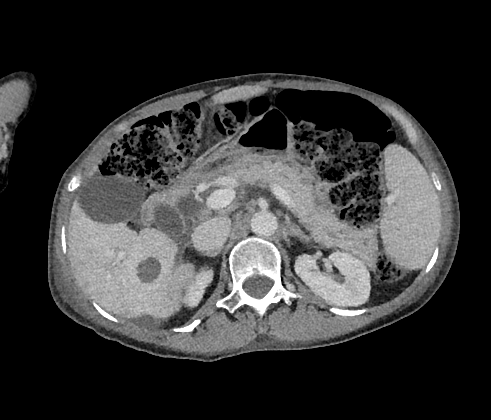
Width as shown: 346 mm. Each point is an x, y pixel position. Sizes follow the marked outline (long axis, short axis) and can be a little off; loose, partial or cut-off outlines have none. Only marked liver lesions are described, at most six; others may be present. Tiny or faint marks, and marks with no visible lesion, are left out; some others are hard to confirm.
CT of the liver, portal venous phase, axial slice, soft-tissue window, W 350 L 50.
This slice shows a hypoattenuating lesion in the right liver lobe, toward the back, about 19 x 17 mm. It is hypoattenuating to the liver parenchyma by about 80 HU (30 versus 110 HU). It is well circumscribed.